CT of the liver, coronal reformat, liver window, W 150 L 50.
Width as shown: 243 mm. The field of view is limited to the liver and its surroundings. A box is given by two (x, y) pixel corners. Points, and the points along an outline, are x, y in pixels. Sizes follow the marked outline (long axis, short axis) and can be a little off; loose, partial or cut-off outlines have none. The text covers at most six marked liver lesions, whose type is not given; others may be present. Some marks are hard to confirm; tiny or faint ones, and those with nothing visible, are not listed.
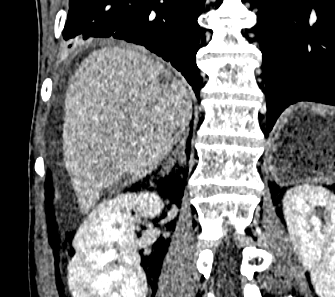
On this image: There is a hypoattenuating lesion in the right hepatic lobe, measuring about 11 by 9 mm. It is hypoattenuating to the liver parenchyma by about 35 HU (35 versus 70 HU). Location on the image: (158, 74)-(171, 86).
Conclusion: Hypoattenuating lesion in the right hepatic lobe, up to 1.1 cm here.